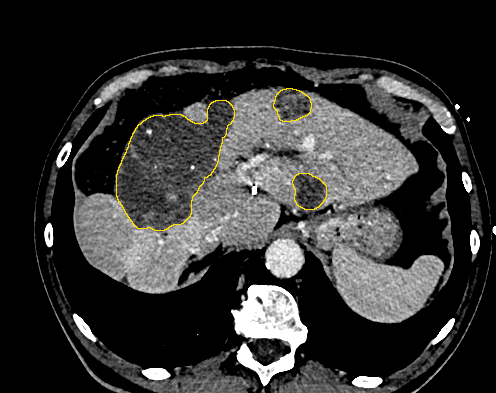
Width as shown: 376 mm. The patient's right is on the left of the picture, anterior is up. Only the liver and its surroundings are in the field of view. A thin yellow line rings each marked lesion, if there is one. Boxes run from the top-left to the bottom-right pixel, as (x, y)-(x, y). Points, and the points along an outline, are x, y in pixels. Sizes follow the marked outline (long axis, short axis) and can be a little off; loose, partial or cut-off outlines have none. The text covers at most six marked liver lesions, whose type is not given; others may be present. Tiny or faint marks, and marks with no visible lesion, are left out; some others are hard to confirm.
CT of the upper abdomen with intravenous contrast, portal venous phase, transverse slice, liver window, W 180 L 90.
{"findings": "Three focal liver lesions are marked on this slice. (1) 117 by 65 mm hypoattenuating, poorly enhancing mass in the liver, subcapsular, at (168, 157). (2) 28 by 25 mm hypoattenuating focal lesion in the left lobe, at (310, 192). (3) Rounded poorly enhancing, hypoattenuating lesion, 28 by 24 mm, in the left lobe, subcapsular, at (291, 104).", "appearance": "Lesion 1 is hypoattenuating to the liver parenchyma by about 60 HU (45 versus 105 HU). It is well circumscribed.", "impression": "Multiple liver lesions in both lobes, up to 11.7 cm here. All are hypoattenuating to the liver."}